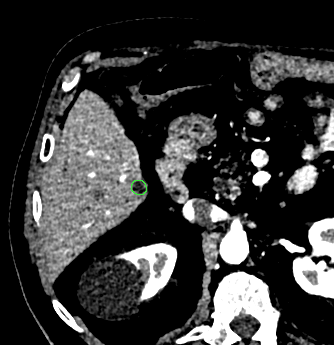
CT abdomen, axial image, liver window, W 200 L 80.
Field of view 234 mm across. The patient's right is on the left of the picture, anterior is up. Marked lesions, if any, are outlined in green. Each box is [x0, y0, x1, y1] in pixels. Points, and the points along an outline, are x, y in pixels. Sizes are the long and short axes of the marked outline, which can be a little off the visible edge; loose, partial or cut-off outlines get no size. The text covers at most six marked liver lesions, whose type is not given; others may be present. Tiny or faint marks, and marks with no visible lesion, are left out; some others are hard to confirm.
- Findings: There is a rounded hypoattenuating lesion in the right liver lobe, subcapsular, measuring about 1.0 x 0.9 cm.
- Appearance: Its attenuation is about 5 HU; the adjacent liver is about 90 HU.
- Impression: Rounded hypoattenuating lesion in the right liver lobe, up to 1.0 cm here.